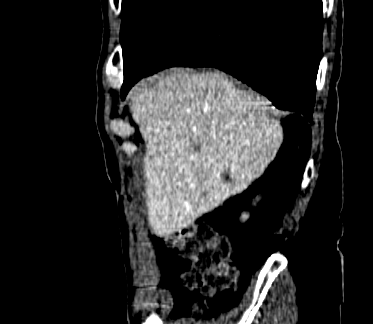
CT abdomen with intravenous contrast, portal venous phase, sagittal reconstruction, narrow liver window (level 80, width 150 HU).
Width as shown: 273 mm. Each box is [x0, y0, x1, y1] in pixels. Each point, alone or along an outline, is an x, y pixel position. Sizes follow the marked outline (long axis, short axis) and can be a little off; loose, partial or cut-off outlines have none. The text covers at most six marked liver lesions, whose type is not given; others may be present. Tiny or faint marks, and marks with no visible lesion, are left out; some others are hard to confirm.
FINDINGS: Two focal liver lesions are marked on this plane. (1) Round poorly enhancing, hypoattenuating lesion, 11 x 10 mm, in the right hepatic lobe, within [222, 170, 234, 183]. (2) Hypoattenuating lesion, 6 mm, in the right lobe, within [193, 144, 200, 151]. Lesion 2 is too small to characterize. Lesion 1 measures about 55 HU against about 110 HU in the liver around it.
Summary: Two liver lesions in the right lobe, the largest 1.1 cm on this plane.